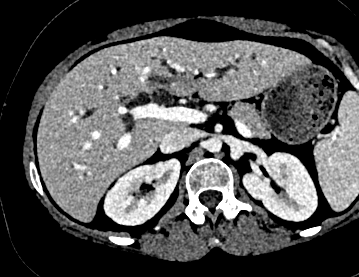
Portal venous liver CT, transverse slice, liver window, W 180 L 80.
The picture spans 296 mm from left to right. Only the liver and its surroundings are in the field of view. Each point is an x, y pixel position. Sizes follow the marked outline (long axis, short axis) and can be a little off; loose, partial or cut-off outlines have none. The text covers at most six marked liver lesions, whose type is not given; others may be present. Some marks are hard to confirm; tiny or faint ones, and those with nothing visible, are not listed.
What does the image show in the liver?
Hypoattenuating mass lesion in the liver.
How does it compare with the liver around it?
Its attenuation is about 70 HU; the adjacent liver is about 95 HU. It is partially enhancing, ranging from about 20 to 95 HU.
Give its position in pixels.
It lies at (165, 86).